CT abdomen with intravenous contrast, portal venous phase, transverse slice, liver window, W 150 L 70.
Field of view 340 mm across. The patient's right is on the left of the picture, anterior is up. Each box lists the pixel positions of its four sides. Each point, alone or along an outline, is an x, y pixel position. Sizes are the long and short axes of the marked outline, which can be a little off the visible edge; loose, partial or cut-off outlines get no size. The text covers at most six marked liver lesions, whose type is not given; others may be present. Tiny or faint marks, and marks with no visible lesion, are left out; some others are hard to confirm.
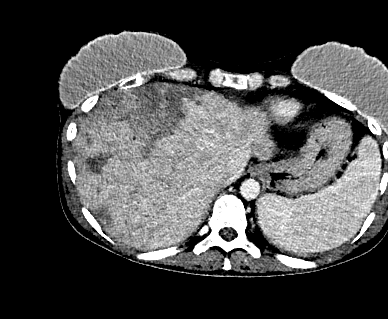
{"findings": "This slice shows four marked areas, which belong to two liver lesions. (1a) Large lobulated hypoattenuating part, in the liver, at (154, 112). (1b) 23 by 17 mm hypoattenuating, poorly enhancing part in the right liver lobe, outline (100, 153) (104, 153) (108, 155) (106, 162) (103, 165) (99, 173) (90, 172) (87, 170) (85, 166) (84, 163) (85, 160) (88, 157) (94, 156). (1c) Hypoattenuating, poorly enhancing part, in the right hepatic lobe, at (102, 213). (2) Hypoattenuating focal lesion, 6 by 4 mm, in the right liver lobe, within left=87, top=139, right=91, bottom=144. Lesion 2 is too small to characterize.", "appearance": "Part 1a measures about 60 HU against about 90 HU in the liver around it. Its outline is notched, as when neighboring lesions touch.", "impression": "Multiple liver lesions. All are hypoattenuating to the liver."}